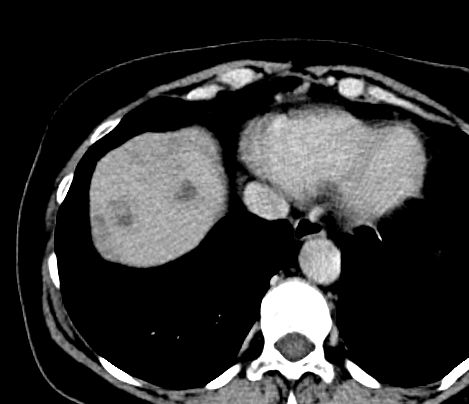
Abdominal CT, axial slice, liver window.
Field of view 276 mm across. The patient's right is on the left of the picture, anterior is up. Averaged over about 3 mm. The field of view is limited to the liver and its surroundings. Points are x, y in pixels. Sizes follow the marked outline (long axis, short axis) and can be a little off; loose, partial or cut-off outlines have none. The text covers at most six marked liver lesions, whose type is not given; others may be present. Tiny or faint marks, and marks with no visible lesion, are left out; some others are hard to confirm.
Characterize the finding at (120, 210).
Hypoattenuating lesion in the right hepatic lobe, about 19 by 15 mm. Its attenuation is about 55 HU; the adjacent liver is about 80 HU.
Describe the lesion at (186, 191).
Rounded hypoattenuating lesion in the right lobe, about 14 by 13 mm. Its attenuation is about 40 HU; the adjacent liver is about 80 HU.